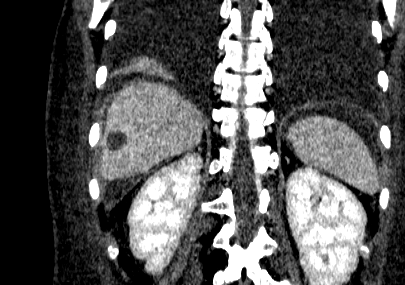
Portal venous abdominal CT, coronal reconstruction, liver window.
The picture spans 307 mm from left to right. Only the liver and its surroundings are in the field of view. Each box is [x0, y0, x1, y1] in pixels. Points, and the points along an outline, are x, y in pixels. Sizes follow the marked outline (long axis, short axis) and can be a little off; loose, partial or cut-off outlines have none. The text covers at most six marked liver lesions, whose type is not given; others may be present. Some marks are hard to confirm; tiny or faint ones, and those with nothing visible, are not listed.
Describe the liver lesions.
Hypoattenuating lesion in the right lobe, about 16 x 15 mm.
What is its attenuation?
Its attenuation is about 35 HU; the adjacent liver is about 115 HU. It is well circumscribed.
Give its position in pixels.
Outline: 114,131 119,131 123,133 126,137 126,144 120,149 110,149 107,145 108,136 111,132.